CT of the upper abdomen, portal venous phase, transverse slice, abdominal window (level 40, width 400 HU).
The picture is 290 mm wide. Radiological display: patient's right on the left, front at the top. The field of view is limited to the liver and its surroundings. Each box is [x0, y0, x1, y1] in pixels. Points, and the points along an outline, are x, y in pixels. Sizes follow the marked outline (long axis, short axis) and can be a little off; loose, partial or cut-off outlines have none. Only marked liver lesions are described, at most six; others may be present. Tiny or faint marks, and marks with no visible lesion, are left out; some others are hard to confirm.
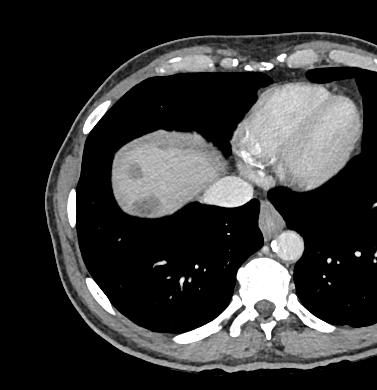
On this image: This slice shows three marked areas, which belong to two liver lesions. (1) Oval poorly enhancing, hypoattenuating lesion, 22 by 15 mm, in the right hepatic lobe, abutting the liver capsule, within [133, 195, 160, 214]. (2a) Hypoattenuating part in the liver, at (163, 142). This slice passes near its upper end. (2b) Round hypoattenuating part in the right lobe, at (133, 170). This slice passes near its upper end. Lesion 1 measures about 45 HU against about 105 HU in the liver around it. Its margin is well defined.
Conclusion: Multiple liver lesions. All are hypoattenuating to the liver.